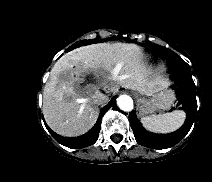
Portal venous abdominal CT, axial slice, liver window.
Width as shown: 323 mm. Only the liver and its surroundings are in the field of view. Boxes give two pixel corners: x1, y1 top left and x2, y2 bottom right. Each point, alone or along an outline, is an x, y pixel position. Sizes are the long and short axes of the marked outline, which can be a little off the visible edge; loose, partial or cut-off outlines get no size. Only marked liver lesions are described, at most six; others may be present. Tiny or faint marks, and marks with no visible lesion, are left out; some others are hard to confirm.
FINDINGS: This slice shows two marked liver lesions. (1) Large lobulated hypoattenuating mass in the liver, at (83, 80). (2) Mildly hypoattenuating lesion, in the left lobe, at (151, 76). Lesion 1's attenuation is about 85 HU; the adjacent liver is about 115 HU. It enhances unevenly, from about 45 to 105 HU. It may consist of adjoining lesions.
Summary: Multiple liver lesions in both lobes.